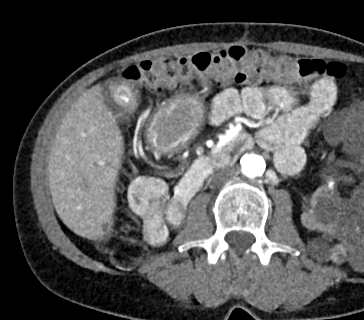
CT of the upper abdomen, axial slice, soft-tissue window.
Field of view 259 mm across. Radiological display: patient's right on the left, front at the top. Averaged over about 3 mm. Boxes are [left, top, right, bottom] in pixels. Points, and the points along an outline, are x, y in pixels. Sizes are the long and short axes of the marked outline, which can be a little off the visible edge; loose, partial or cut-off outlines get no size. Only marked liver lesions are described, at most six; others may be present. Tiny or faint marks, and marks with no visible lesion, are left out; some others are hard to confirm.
- Findings: A hypoattenuating focal lesion is seen in the right lobe, posteriorly; it measures about 6 mm on this slice. At this size it is too small to characterize.
- Position: It lies within [102, 224, 108, 231].
- Impression: Hypoattenuating focal lesion, 6 mm, in the right lobe.